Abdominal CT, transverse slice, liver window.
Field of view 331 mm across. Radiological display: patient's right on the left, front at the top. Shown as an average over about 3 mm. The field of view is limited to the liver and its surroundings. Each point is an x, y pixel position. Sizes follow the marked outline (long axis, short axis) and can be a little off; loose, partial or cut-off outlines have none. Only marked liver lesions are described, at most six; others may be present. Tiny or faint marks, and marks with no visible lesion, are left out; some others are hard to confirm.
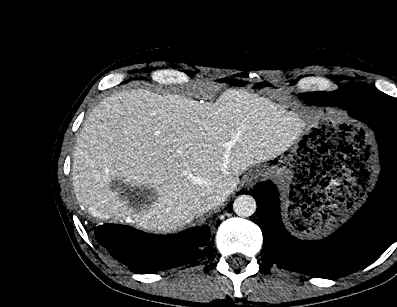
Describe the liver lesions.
Ovoid hypoattenuating lesion in the right lobe, posteriorly, about 42 x 24 mm.
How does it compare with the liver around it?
Its attenuation is about 50 HU; the adjacent liver is about 95 HU.